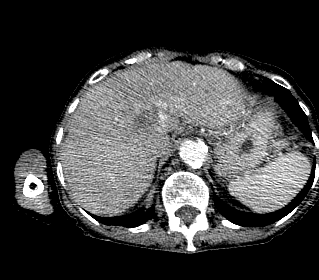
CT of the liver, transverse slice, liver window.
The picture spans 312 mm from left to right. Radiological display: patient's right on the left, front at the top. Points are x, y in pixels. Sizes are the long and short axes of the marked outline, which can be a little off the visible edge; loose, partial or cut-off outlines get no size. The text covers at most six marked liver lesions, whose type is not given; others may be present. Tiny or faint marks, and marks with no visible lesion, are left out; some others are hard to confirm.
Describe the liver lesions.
Hypoattenuating mass lesion in the liver.
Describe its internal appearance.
Its attenuation is about 55 HU; the adjacent liver is about 80 HU.
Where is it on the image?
It lies at (144, 121).